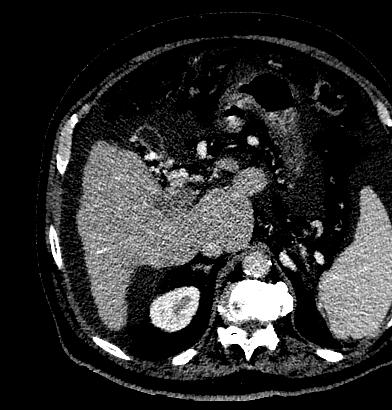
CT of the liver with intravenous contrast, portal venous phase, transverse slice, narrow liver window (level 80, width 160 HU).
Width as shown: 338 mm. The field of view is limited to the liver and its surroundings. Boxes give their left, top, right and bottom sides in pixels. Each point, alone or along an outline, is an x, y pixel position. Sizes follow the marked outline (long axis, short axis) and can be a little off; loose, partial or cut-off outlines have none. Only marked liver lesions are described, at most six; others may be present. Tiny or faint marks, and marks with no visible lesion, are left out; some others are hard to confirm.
Findings: There is a hypoattenuating lesion in the right lobe. It is larger on the slices above. It measures about 50 HU against about 75 HU in the liver around it. Position: (159, 203).
Conclusion: Hypoattenuating lesion in the right lobe.